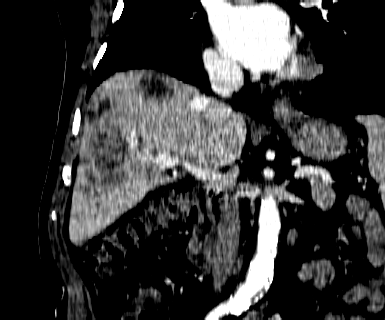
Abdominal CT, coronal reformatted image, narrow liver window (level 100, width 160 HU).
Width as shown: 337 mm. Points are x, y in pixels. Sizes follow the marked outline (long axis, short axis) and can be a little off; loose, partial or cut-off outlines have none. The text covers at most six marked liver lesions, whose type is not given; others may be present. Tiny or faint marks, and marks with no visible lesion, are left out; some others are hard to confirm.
Two marked liver lesions are seen on this plane. (1) Lobulated hypoattenuating mass lesion, 8.9 x 4.6 cm overall, in the right lobe, at (108, 162). (2) Hypoattenuating lesion, 3.5 x 3.0 cm, in the right liver lobe, subcapsular, at (154, 85). Lesion 1 measures about 75 HU against about 105 HU in the liver around it. It is heterogeneous, ranging from about 40 to 105 HU. It could be a cluster of lesions or two adjacent lesions that have merged.